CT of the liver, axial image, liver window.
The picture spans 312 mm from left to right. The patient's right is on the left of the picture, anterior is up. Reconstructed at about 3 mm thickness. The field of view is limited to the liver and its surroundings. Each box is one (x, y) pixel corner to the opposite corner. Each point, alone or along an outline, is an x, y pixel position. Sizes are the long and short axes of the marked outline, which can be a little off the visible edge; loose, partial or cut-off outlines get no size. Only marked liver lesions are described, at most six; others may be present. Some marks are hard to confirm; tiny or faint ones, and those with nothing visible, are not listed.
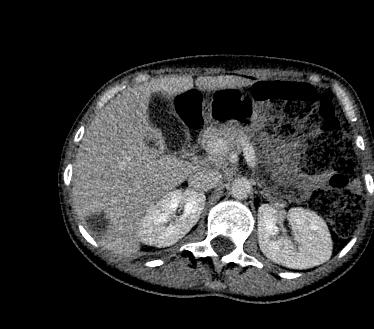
Two marked liver lesions are seen on this slice. (1) 24 x 21 mm round hypoattenuating lesion in the right hepatic lobe, posteriorly, within (84, 211) to (109, 238). (2) 15 x 12 mm hypoattenuating lesion in the liver, within (144, 134) to (158, 148). Lesion 1 is hypoattenuating to the liver parenchyma by about 55 HU (35 versus 90 HU). A markedly hyperattenuating focus of over 300 HU lies within it at (85, 231).